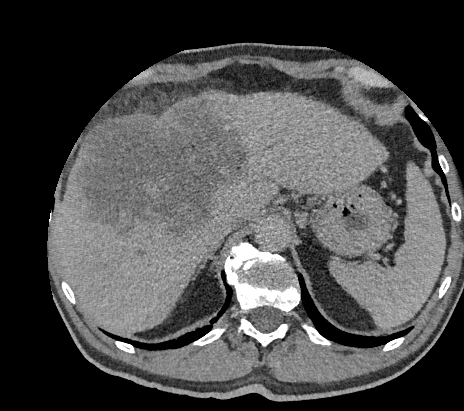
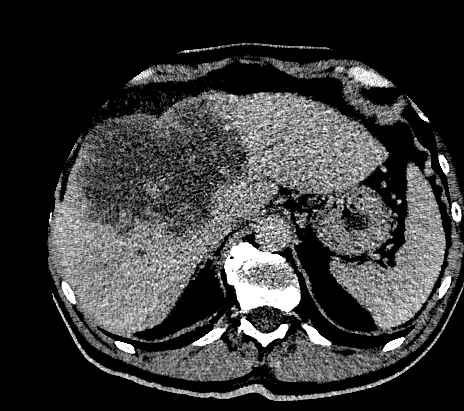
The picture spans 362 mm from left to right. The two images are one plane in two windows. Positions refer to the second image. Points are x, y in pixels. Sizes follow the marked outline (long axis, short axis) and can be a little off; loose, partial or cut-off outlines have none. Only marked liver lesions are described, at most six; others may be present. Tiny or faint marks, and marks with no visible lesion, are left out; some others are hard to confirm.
CT of the liver, axial slice, shown in an abdominal window and a narrow liver window.
- Findings: A hypoattenuating mass is seen in the liver; it measures about 14.4 x 11.2 cm on this slice.
- Appearance: It measures about 35 HU against about 80 HU in the liver around it.
- Impression: Hypoattenuating mass in the liver, 14.4 cm on this slice.